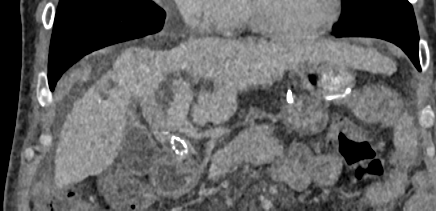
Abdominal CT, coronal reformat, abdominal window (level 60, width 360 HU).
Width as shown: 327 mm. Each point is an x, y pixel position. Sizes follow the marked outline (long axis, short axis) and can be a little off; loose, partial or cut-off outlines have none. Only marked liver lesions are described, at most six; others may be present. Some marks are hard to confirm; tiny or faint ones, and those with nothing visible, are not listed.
- Findings: Lesion in the right lobe.
- Position: (107, 87).
- Impression: Lesion in the right lobe.